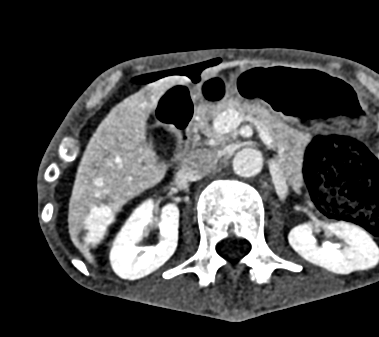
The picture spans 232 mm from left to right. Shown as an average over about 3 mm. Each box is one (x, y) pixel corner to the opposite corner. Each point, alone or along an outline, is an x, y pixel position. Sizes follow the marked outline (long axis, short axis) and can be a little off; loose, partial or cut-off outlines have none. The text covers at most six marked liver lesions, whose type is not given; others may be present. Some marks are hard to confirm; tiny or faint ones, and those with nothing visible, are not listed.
Portal venous CT of the liver, axial image, narrow liver window (level 100, width 200 HU).
- Findings: A hyperattenuating focal lesion is seen in the right liver lobe, toward the back. It is larger on the slices above.
- Appearance: It is hyperattenuating to the liver parenchyma by about 55 HU (180 versus 125 HU).
- Position: It lies at (99, 218).
- Impression: Hyperattenuating focal lesion in the right liver lobe.